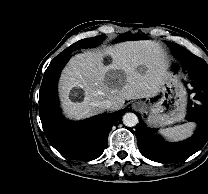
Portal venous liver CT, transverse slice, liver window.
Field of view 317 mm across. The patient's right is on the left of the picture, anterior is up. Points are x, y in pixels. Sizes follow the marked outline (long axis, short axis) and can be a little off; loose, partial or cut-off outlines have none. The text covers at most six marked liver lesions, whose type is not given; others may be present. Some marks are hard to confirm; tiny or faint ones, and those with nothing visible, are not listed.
On this image: Four marked liver lesions are seen on this slice. (1) Round hypoattenuating mass lesion, 37 by 34 mm, mostly in the left hepatic lobe, at (115, 79). (2) Round poorly enhancing, hypoattenuating lesion, 26 by 25 mm, mainly in the right lobe, at (77, 94). (3) Round hypoattenuating focal lesion, 18 by 15 mm, in the left liver lobe, at (141, 69). (4) 17 by 15 mm round hypoattenuating lesion in the left liver lobe, at (107, 60). Lesion 1 measures about 65 HU against about 95 HU in the liver around it.
Summary: Four liver lesions in both lobes, the largest 3.7 cm on this slice. All are hypoattenuating to the liver.